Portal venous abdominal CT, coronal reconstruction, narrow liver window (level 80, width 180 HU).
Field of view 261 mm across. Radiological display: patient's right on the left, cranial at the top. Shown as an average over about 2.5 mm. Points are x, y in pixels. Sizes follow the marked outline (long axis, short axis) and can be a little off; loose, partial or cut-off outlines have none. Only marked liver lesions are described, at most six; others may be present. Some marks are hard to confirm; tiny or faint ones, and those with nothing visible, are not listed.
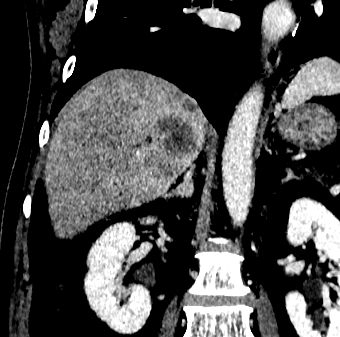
- Findings: Two focal liver lesions are marked on this plane. (1) Lobulated hypoattenuating lesion, mainly in the right lobe, at (176, 138). (2) Hypoattenuating lesion, in the liver, at (190, 106).
- Appearance: Lesion 1's attenuation is about 55 HU; the adjacent liver is about 95 HU. It enhances only in part, measuring from about 25 to 90 HU. It may consist of adjoining lesions.
- Impression: Two liver lesions on this plane.